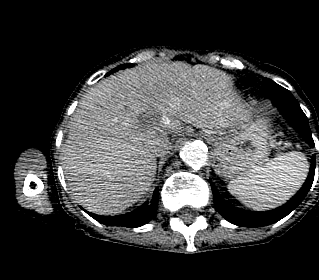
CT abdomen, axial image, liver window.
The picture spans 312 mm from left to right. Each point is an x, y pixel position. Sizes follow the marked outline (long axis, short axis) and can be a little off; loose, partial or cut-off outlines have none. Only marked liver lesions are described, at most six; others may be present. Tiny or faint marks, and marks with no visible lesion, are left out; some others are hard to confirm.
Description: A hypoattenuating focal lesion is seen in the liver. It is hypoattenuating to the liver parenchyma by about 25 HU (50 versus 75 HU). It lies at (146, 120).
Conclusion: Hypoattenuating focal lesion in the liver.